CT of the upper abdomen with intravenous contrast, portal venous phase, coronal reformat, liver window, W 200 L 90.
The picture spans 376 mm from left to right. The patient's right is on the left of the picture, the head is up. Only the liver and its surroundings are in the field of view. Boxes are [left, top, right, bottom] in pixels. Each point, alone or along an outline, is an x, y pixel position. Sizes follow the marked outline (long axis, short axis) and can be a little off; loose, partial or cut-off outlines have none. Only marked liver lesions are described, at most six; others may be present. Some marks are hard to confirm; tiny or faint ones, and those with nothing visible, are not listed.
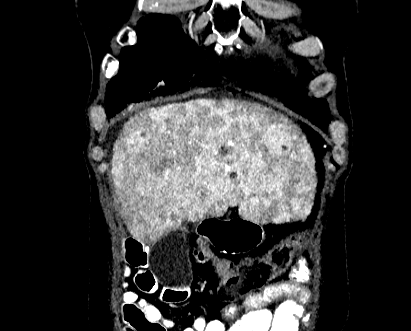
FINDINGS: There are at least seven marked areas on this plane; they are parts of at least three liver lesions. (1a) Large lobulated faintly hypoattenuating part, mainly in the left lobe, at (182, 145). (1b) Large part with heterogeneous enhancement, in the left liver lobe, at (250, 123). (1c) Slightly hypoattenuating part in the left liver lobe, at (291, 193). (2) Hypoattenuating focal lesion, 0.8 cm, in the left lobe, within [229, 172, 236, 178]. (1d) Mildly hypoattenuating part in the left hepatic lobe, at (294, 132). (1e) Hypoattenuating part, in the liver, at (143, 134). Lesion 2 is too small to characterize. Part 1a's attenuation is about 120 HU; the adjacent liver is about 135 HU. It may consist of adjoining lesions.
Summary: Multiple liver lesions.